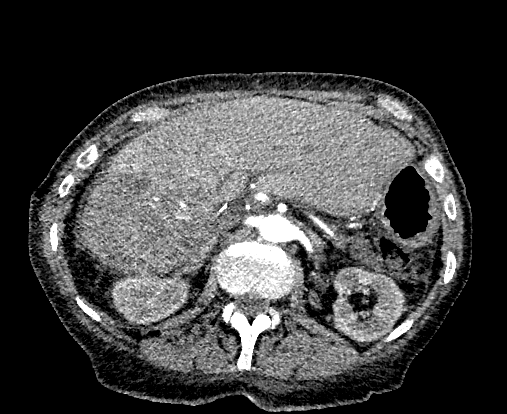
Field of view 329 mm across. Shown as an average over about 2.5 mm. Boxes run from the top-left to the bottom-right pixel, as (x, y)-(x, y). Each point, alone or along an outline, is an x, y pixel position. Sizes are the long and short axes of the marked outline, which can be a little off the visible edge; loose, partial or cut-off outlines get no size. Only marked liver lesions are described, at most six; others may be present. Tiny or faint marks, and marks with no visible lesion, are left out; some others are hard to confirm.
Liver CT, axial slice, liver window.
{"findings": "This slice shows two marked areas that join into one lesion outside it. (1a) Part mainly in the right lobe, at (167, 244). It is larger on the slices above. (1b) Part in the right liver lobe, at (131, 188). It is larger on the slices above."}